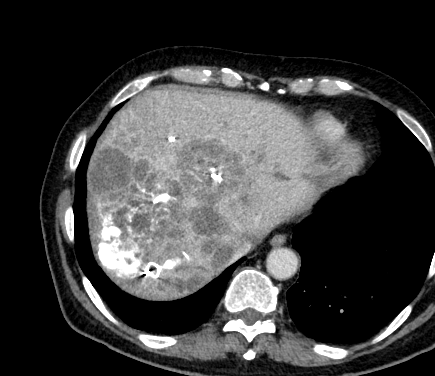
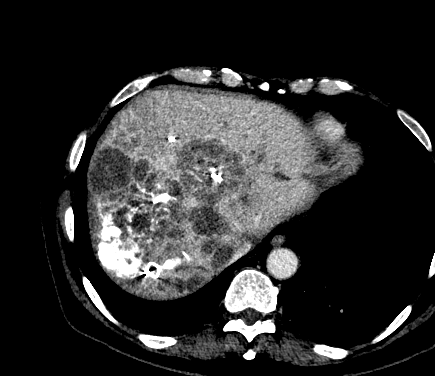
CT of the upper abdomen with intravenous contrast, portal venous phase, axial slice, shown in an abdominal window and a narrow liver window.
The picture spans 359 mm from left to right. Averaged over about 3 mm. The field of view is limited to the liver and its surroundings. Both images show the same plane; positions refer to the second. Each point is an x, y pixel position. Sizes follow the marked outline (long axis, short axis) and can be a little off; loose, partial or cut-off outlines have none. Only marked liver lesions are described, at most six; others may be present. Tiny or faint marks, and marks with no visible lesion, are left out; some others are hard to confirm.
Large heterogeneous lesion in the liver. It contains markedly hyperattenuating material (over 300 HU). It lies at (158, 235).